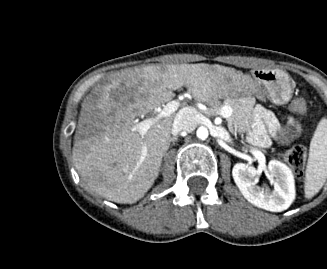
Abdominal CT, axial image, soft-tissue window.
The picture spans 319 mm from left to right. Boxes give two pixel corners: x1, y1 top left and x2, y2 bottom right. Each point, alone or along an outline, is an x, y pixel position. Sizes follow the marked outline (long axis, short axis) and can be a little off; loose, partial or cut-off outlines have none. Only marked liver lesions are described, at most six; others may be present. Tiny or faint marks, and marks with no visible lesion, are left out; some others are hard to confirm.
This slice shows at least five marked areas, which belong to at least four liver lesions. (1a) Large lobulated hypoattenuating part, mostly in the right hepatic lobe, at (99, 120). (1b) Lobulated hypoattenuating part, in the right liver lobe, toward the back, at (96, 176). (2) Hypoattenuating lesion, in the right lobe, at (115, 164). (3) 7 mm hypoattenuating lesion in the liver, within x1=160 y1=66 x2=165 y2=72. (4) Hypoattenuating lesion in the left hepatic lobe, at (227, 78). This slice passes near its upper end. At this size, lesion 3 is too small to characterize. Part 1a is hypoattenuating to the liver parenchyma by about 30 HU (75 versus 105 HU). It could be a cluster of lesions or two adjacent lesions that have merged.